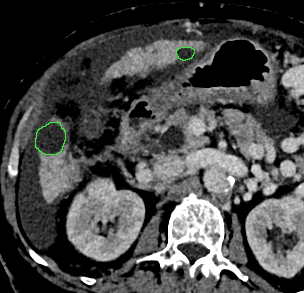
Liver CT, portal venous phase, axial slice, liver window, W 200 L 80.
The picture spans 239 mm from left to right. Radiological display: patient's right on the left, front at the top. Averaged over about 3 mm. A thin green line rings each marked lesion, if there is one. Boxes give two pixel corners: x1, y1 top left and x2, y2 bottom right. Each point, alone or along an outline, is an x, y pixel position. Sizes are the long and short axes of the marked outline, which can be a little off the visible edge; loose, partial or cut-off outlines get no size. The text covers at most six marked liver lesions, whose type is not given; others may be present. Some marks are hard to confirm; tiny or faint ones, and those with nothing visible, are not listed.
Two marked liver lesions are seen on this slice. (1) 26 by 22 mm round lesion in the right liver lobe, at (50, 139). (2) 13 by 9 mm oval hypoattenuating focal lesion in the left lobe, at (184, 53).